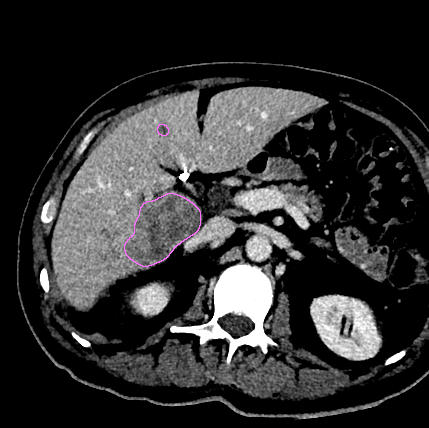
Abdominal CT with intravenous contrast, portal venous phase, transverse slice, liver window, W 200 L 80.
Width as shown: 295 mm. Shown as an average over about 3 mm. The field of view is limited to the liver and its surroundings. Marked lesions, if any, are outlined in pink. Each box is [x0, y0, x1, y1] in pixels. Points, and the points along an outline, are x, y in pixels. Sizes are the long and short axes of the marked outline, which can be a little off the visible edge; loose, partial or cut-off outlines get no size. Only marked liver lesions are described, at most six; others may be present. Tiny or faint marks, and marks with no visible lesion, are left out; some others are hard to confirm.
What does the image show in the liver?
This slice shows two marked liver lesions. (1) 58 x 37 mm ovoid poorly enhancing, hypoattenuating lesion mostly in the right hepatic lobe, subcapsular, at (164, 223). (2) 7 mm hypoattenuating focal lesion in the liver, at (162, 129). Lesion 2 is too small to characterize.
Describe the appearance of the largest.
Lesion 1's attenuation is about 60 HU; the adjacent liver is about 95 HU.